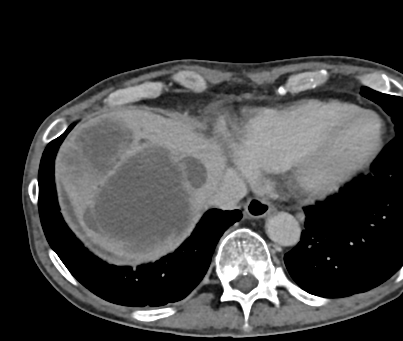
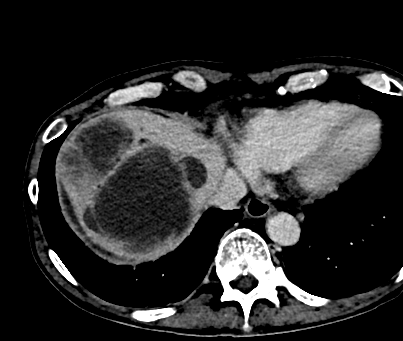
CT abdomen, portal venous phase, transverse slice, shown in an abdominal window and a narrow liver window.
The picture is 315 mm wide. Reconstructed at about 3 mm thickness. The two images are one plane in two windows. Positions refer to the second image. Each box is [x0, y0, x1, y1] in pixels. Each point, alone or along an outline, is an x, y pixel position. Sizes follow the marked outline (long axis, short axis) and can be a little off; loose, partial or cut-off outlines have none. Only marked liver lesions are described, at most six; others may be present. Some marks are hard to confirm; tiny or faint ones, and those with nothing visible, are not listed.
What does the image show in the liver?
This slice shows a lobulated hypoattenuating lesion mainly in the right lobe, about 116 x 90 mm overall.
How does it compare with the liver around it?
Its attenuation is about 30 HU; the adjacent liver is about 85 HU. It may consist of adjoining lesions.
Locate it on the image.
Its bounding box is [60, 118, 206, 252].